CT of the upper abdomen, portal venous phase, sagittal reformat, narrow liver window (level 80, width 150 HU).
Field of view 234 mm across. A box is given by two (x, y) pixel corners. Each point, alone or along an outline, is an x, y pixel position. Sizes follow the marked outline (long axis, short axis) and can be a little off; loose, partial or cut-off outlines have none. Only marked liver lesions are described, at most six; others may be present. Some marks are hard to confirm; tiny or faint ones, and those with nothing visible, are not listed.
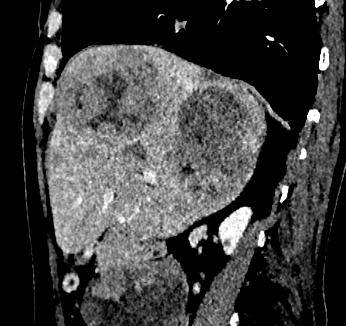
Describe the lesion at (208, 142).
Large hypoattenuating lesion in the liver. Its attenuation is about 60 HU; the adjacent liver is about 90 HU.
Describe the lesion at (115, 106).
Large lobulated hypoattenuating lesion in the liver. It is hypoattenuating to the liver parenchyma by about 25 HU (70 versus 95 HU). It enhances only in part, measuring from about 35 to 90 HU. It could be a cluster of lesions or two adjacent lesions that have merged.